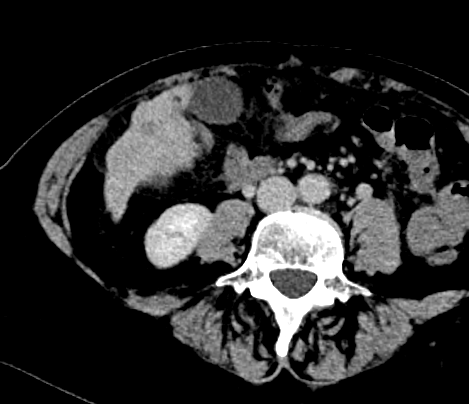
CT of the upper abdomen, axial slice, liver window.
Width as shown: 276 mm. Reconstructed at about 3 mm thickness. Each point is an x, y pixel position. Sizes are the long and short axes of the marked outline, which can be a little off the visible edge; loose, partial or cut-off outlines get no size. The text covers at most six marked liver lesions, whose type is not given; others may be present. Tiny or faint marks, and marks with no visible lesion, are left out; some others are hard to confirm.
- Findings: A hypoattenuating lesion is seen in the liver; it measures about 4 mm on this slice. At this size it is too small to characterize.
- Position: (177, 99).
- Impression: Hypoattenuating lesion in the liver, up to 4 mm here.